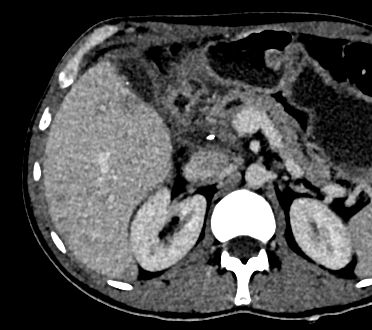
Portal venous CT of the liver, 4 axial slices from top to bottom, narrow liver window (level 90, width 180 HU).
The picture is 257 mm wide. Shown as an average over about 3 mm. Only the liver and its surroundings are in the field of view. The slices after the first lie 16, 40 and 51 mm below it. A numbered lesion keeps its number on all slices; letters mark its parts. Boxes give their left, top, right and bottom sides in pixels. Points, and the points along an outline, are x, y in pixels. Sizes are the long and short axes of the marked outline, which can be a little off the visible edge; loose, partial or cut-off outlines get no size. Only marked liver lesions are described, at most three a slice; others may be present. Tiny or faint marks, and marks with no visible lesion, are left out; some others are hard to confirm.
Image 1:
(1) A hypoattenuating lesion is seen in the right liver lobe, toward the front. It measures about 85 HU against about 105 HU in the liver around it. Position: (130, 103).
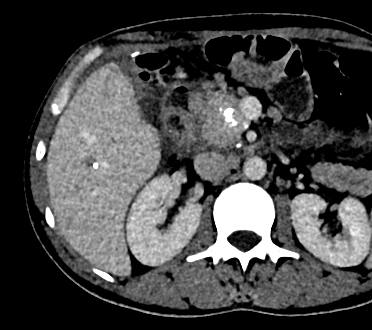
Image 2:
(2) Hypoattenuating lesion in the right hepatic lobe. It lies at (89, 161).
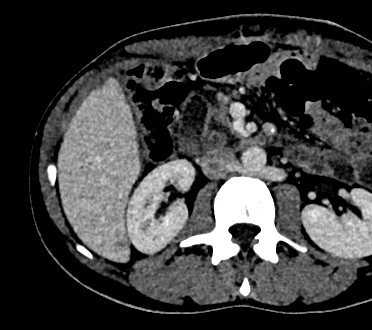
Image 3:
(3) A hypoattenuating focal lesion is seen in the right liver lobe, toward the back; it measures about 9 x 7 mm on this slice. Location on the image: left=115, top=239, right=127, bottom=249.
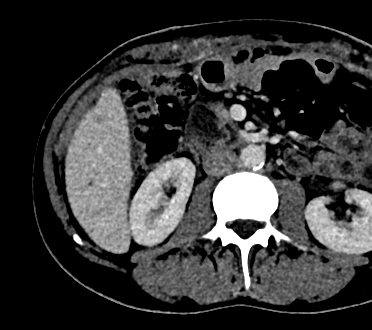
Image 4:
(4) Hypoattenuating lesion in the right lobe, about 3 mm. It is too small to characterize. Position: left=89, top=181, right=92, bottom=185.
Summary: These slices show four marked liver lesions in the right lobe.